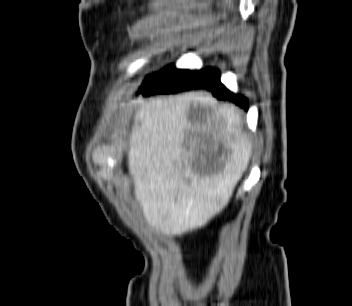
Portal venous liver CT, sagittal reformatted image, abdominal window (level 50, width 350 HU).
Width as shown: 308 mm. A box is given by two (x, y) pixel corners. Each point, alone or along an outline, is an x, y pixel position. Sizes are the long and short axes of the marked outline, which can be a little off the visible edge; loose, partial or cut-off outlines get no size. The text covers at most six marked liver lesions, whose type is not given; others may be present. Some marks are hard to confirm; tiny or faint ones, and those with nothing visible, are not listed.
Findings: This plane shows at least two marked liver lesions. (1) 69 by 45 mm hypoattenuating lesion in the right lobe, outline (189, 103) (209, 103) (224, 117) (225, 139) (231, 149) (231, 153) (224, 170) (221, 173) (215, 173) (214, 176) (192, 176) (191, 173) (185, 173) (184, 176) (180, 176) (175, 168) (175, 163) (181, 159) (183, 153) (181, 143) (184, 129) (189, 125) (187, 119). (2) 3 mm hypoattenuating lesion in the right lobe, outline (138, 123) (140, 123) (140, 125) (138, 125). Lesion 2 is too small to characterize. Lesion 1 measures about 55 HU against about 120 HU in the liver around it. It enhances only in part, measuring from about 25 to 95 HU.
Summary: Multiple liver lesions in the right lobe, up to 6.9 cm here.